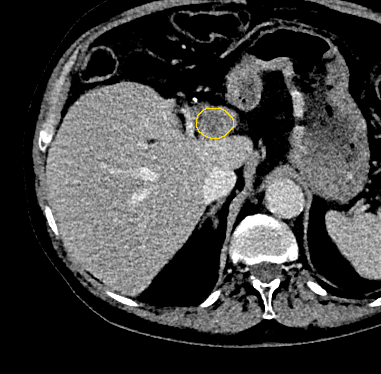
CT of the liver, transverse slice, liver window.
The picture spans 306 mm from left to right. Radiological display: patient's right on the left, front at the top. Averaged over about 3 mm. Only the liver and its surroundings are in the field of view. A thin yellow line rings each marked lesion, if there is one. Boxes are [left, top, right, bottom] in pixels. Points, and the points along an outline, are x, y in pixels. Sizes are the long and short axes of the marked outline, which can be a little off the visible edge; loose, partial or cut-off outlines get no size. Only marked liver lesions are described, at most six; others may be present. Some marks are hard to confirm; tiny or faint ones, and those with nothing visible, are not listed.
On this image: A hypoattenuating focal lesion is seen in the liver; it measures about 29 x 24 mm on this slice. It is hypoattenuating to the liver parenchyma by about 30 HU (45 versus 75 HU).
Impression: Hypoattenuating focal lesion in the liver, 2.9 cm on this slice.